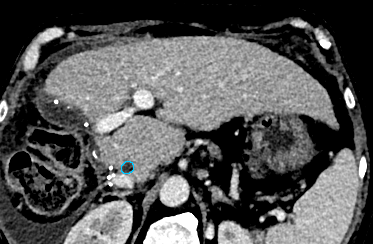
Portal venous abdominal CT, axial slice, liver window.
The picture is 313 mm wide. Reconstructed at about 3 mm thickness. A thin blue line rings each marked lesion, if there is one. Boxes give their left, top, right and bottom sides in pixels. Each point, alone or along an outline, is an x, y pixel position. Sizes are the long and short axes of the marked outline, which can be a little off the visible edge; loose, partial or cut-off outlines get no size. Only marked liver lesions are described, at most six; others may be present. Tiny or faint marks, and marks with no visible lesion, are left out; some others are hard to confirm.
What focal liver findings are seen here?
This slice shows a hypoattenuating lesion in the liver, about 1.0 x 0.8 cm.
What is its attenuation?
Its attenuation is about 20 HU; the adjacent liver is about 90 HU. Its margin is well defined.